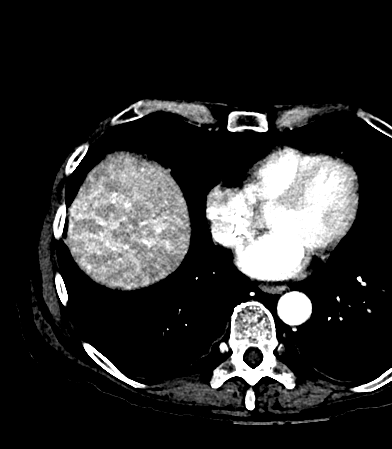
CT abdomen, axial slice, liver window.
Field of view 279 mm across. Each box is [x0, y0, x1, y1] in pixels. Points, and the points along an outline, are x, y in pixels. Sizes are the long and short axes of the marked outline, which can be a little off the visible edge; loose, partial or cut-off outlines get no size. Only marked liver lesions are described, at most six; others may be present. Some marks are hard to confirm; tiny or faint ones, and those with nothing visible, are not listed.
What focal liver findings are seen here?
There is an ovoid hypoattenuating lesion in the right hepatic lobe, measuring about 15 x 9 mm.
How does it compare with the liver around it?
Its attenuation is about 110 HU; the adjacent liver is about 135 HU.
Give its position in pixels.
It lies within [76, 220, 96, 231].